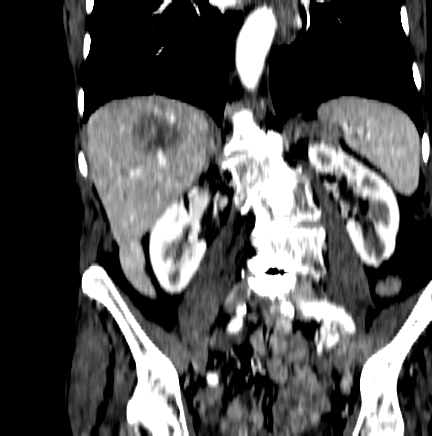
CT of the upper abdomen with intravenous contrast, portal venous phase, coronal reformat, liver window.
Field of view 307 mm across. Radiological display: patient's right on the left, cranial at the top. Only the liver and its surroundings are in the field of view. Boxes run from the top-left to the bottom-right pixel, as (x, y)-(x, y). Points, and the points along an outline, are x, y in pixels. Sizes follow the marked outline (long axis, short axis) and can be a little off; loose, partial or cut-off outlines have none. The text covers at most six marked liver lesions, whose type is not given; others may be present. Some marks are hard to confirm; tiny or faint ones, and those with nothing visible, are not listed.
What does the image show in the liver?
A hypoattenuating lesion is seen in the right lobe.
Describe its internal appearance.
It measures about 75 HU against about 115 HU in the liver around it.
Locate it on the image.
It lies at (155, 136).